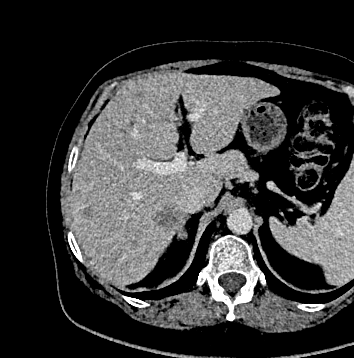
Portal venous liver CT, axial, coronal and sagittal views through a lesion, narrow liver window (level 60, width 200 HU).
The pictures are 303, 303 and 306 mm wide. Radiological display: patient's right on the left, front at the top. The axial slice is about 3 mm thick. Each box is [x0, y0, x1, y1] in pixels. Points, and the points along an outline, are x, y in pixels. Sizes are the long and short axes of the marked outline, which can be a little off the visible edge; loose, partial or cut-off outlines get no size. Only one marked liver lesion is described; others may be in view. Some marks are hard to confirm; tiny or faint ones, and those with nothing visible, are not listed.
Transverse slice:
This slice shows a rounded hypoattenuating lesion in the right liver lobe, about 24 x 22 mm. Its attenuation is about 50 HU; the adjacent liver is about 80 HU. Outline: 164,205 173,206 179,213 179,221 170,229 161,227 153,220 154,214.
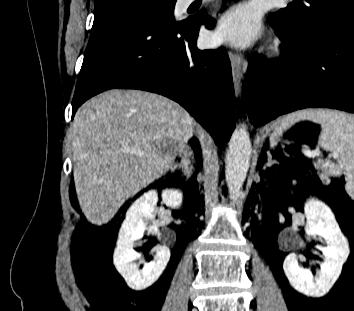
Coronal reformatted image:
24 x 18 mm. Its outline runs through 166,137 174,138 179,143 179,151 174,156 162,157 155,151 152,145 153,141.
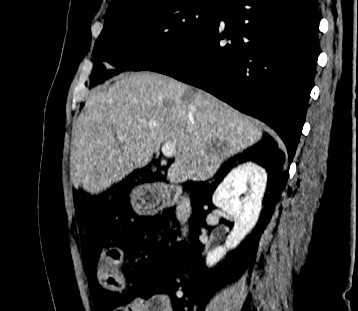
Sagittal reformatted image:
22 x 18 mm. Its outline runs through 213,137 224,139 227,141 229,145 229,149 225,156 214,157 206,153 205,151 206,141.
Impression: The lesion spans 25 mm transverse, 21 mm anteroposterior and 18 mm craniocaudal, volume about 4.5 mL.